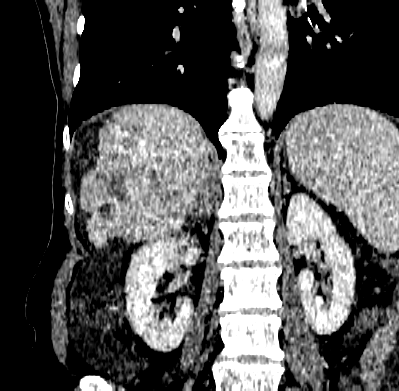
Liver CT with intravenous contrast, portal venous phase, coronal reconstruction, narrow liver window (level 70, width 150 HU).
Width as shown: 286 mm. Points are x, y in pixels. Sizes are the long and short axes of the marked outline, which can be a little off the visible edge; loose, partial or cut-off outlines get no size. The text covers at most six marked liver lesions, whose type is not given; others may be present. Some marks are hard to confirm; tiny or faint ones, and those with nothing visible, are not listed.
Description: A poorly enhancing, hypoattenuating mass is seen in the right lobe. It is hypoattenuating to the liver parenchyma by about 35 HU (55 versus 90 HU). Its outline is notched, as when neighboring lesions touch. Position: (114, 183).
Summary: Poorly enhancing, hypoattenuating mass in the right lobe on this plane.